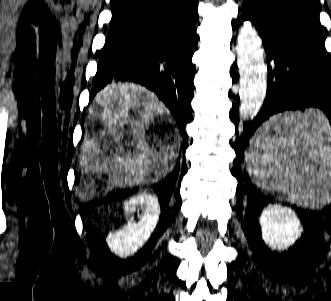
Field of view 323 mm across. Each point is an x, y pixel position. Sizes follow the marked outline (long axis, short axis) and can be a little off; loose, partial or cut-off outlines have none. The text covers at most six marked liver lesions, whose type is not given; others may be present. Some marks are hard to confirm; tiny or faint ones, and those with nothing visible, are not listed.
Portal venous abdominal CT, coronal reconstruction, narrow liver window (level 70, width 160 HU).
FINDINGS: One marked liver lesion appears as three separate parts on this plane. (1a) Large hypoattenuating part mainly in the right lobe, subcapsular, at (160, 133). (1b) 27 x 26 mm rounded hypoattenuating part in the right lobe, subcapsular, at (98, 183). (1c) 11 x 9 mm poorly enhancing, hypoattenuating part in the right liver lobe, at (114, 104). Part 1a is hypoattenuating to the liver parenchyma by about 40 HU (35 versus 75 HU). It is partially enhancing, ranging from about -10 to 65 HU. It could be a cluster of lesions or two adjacent lesions that have merged.